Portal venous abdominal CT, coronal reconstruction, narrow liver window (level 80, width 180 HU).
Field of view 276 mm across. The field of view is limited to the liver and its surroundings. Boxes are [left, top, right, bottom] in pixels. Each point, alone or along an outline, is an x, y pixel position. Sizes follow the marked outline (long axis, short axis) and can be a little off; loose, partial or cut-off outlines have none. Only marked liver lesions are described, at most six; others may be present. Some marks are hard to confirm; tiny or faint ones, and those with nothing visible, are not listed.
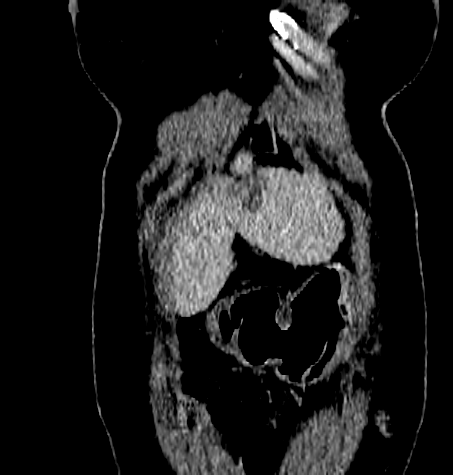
FINDINGS: This plane shows a hypoattenuating focal lesion in the left hepatic lobe. It measures about 60 HU against about 95 HU in the liver around it. It enhances only in part, measuring from about 30 to 85 HU. It lies at (248, 191).
IMPRESSION: Hypoattenuating focal lesion in the left hepatic lobe.